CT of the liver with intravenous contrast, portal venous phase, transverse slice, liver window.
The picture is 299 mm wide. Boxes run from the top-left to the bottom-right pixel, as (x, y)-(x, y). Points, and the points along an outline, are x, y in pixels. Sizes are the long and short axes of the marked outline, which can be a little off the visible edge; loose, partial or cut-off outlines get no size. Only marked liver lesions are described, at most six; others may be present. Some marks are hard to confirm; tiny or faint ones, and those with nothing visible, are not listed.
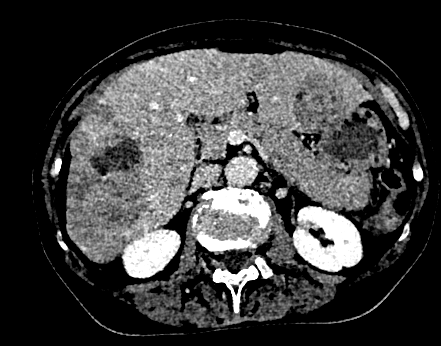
{"findings": "At least two marked liver lesions are seen on this slice. (1) Large hypoattenuating lesion in the right lobe, at (116, 159). It is larger on the slices above. (2) 4.0 x 3.8 cm round mildly hypoattenuating mass in the left liver lobe, within (294, 74)-(345, 129).", "appearance": "Lesion 1 measures about 65 HU against about 90 HU in the liver around it. It enhances only in part, measuring from about 25 to 90 HU. It could be a cluster of lesions or two adjacent lesions that have merged.", "impression": "Multiple liver lesions in both lobes."}